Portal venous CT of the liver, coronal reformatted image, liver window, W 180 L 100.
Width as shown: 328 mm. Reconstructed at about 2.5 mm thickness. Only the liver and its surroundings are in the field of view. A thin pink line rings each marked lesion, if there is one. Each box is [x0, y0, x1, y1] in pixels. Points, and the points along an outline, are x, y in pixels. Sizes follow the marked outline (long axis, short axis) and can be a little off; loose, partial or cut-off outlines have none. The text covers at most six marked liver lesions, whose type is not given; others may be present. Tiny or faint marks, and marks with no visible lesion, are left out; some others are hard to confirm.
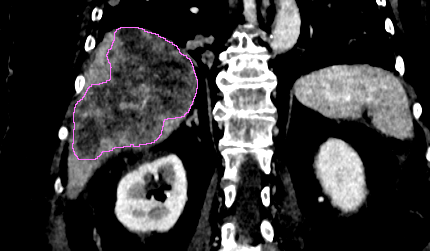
There is a lesion in the right liver lobe, abutting the liver capsule, measuring about 113 by 78 mm. It is partially enhancing, ranging from about 25 to 90 HU.